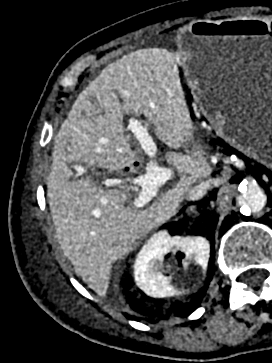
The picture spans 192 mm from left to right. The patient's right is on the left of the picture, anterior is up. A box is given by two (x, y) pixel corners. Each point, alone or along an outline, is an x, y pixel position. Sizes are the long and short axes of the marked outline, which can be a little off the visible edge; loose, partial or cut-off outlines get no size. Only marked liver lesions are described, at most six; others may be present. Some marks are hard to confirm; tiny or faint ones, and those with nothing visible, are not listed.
CT of the upper abdomen with intravenous contrast, portal venous phase, axial image, liver window, W 200 L 80.
{"findings": "This slice shows a hypoattenuating lesion in the right lobe, anteriorly.", "position": "It lies at (92, 98).", "impression": "Hypoattenuating lesion in the right lobe."}